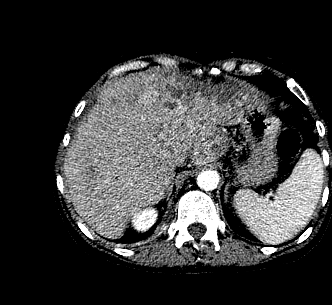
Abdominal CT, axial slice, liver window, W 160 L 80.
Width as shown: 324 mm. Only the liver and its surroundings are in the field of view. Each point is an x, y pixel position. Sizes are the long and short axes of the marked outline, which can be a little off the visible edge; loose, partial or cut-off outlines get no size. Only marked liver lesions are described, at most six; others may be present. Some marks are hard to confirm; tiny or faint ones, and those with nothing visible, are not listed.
{"findings": "This slice shows two marked areas that join into one lesion outside it. (1a) Large hypoattenuating part in the left hepatic lobe, at (186, 94). It is larger on the slices below. (1b) Oval hypoattenuating part in the left lobe, at (171, 105). This slice passes near its upper end.", "appearance": "Part 1a measures about 55 HU against about 80 HU in the liver around it. It could be a cluster of lesions or two adjacent lesions that have merged."}